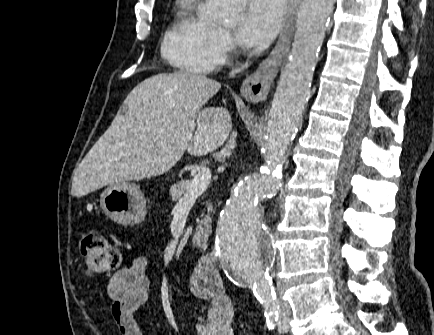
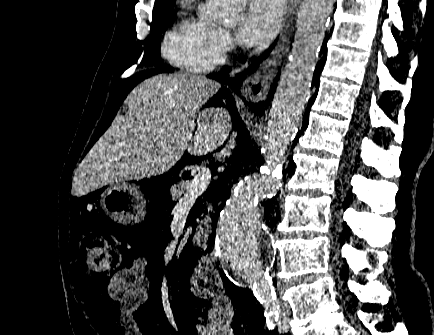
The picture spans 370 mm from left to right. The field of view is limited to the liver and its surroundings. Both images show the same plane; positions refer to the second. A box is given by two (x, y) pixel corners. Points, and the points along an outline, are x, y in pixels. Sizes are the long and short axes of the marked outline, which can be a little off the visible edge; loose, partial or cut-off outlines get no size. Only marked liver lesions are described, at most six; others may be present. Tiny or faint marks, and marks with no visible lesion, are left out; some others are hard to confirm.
Liver CT with intravenous contrast, portal venous phase, sagittal reformatted image, shown in an abdominal window and a narrow liver window.
Findings: This plane shows two marked liver lesions. (1) Hypoattenuating lesion, in the left liver lobe, at (211, 118). Only its margin lies in this plane. (2) 12 x 9 mm hypoattenuating, poorly enhancing focal lesion in the left lobe, within (118, 103)-(128, 115). Lesion 1's attenuation is about 80 HU; the adjacent liver is about 100 HU.
IMPRESSION: Two liver lesions in the left lobe on this plane.